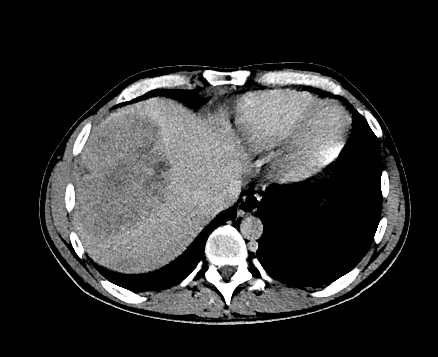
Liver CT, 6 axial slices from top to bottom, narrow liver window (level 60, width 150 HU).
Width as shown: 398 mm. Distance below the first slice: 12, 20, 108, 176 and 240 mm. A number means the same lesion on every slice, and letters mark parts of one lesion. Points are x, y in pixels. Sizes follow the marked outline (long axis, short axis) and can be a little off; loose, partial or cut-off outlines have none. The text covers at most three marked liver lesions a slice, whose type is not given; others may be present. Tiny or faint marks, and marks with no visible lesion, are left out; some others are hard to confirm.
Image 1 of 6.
(1) There is a faintly hypoattenuating lesion mainly in the right lobe, measuring about 121 by 79 mm. It measures about 60 HU against about 75 HU in the liver around it.
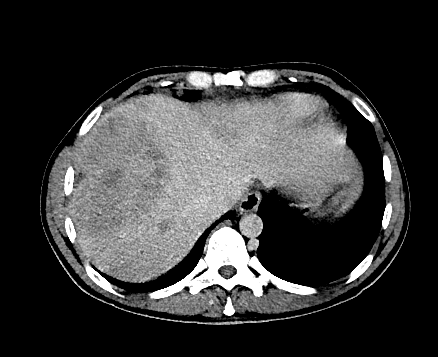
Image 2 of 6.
Two focal liver lesions are marked on this slice. (1) 113 by 81 mm ovoid faintly hypoattenuating lesion mainly in the right lobe, at (123, 171). (2) Hypoattenuating lesion in the right hepatic lobe, at (164, 226). Lesion 1 is hypoattenuating to the liver parenchyma by about 15 HU (65 versus 80 HU).
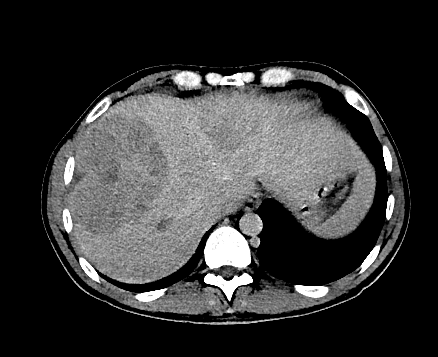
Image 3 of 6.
Three focal liver lesions are marked on this slice. (1) 115 by 85 mm oval faintly hypoattenuating mass lesion mostly in the right hepatic lobe, at (120, 169). (3) Lobulated nearly isoattenuating mass in the left liver lobe, at (227, 130). (2) 15 by 10 mm oval hypoattenuating lesion in the right hepatic lobe, at (163, 224). Lesion 1 measures about 60 HU against about 75 HU in the liver around it.
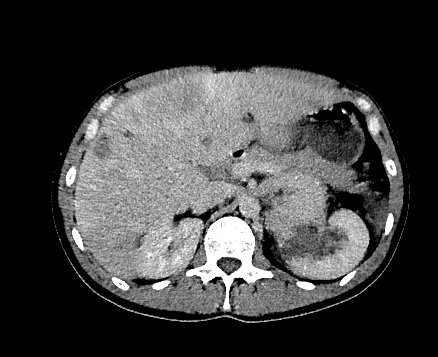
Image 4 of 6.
At least two marked liver lesions are seen on this slice. (4) 23 by 16 mm hypoattenuating lesion in the right hepatic lobe, at (102, 147). (5) Hypoattenuating lesion, 9 mm, in the left hepatic lobe, at (206, 141). Lesion 4 is hypoattenuating to the liver parenchyma by about 25 HU (55 versus 80 HU).
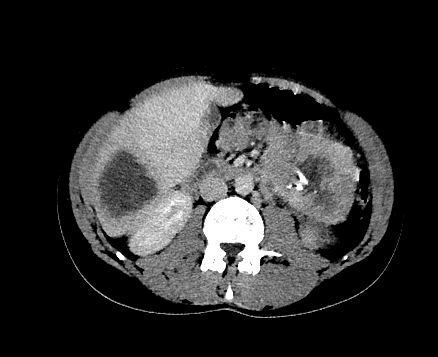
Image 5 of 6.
(6) A hypoattenuating mass is seen in the right hepatic lobe; it measures about 65 by 56 mm on this slice. It measures about 30 HU against about 75 HU in the liver around it.
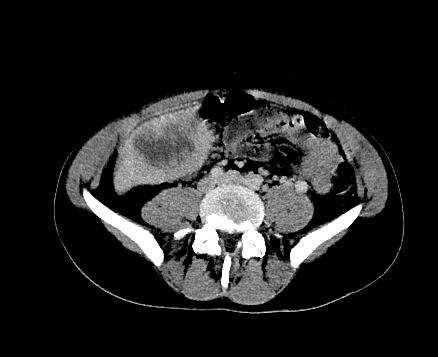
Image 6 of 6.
(7) Ovoid hypoattenuating mass lesion mainly in the right lobe, about 56 by 38 mm. It is hypoattenuating to the liver parenchyma by about 25 HU (45 versus 70 HU).
Impression: These slices show seven marked liver lesions in both lobes.